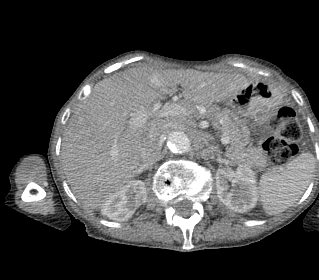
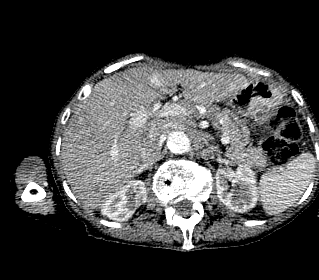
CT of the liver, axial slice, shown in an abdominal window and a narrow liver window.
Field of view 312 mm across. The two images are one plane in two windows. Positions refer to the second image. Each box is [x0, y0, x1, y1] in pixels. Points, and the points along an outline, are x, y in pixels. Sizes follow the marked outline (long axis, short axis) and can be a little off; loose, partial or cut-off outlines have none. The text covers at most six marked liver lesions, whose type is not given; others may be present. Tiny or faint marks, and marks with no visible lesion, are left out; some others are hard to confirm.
This slice shows an ovoid hyperattenuating lesion in the liver, about 12 x 8 mm. It measures about 115 HU against about 70 HU in the liver around it. Outline: 152,75 156,75 159,77 161,79 161,82 159,84 156,84 153,82 151,80.